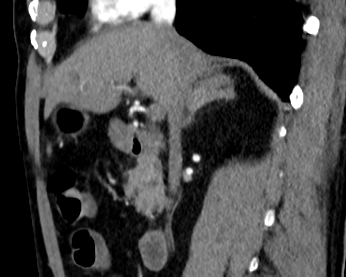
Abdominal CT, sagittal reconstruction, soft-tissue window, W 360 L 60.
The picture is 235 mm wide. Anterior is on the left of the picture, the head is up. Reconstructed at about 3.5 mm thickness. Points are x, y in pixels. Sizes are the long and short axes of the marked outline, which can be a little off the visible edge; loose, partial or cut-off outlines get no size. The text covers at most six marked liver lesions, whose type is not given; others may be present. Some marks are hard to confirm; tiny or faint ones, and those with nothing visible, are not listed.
Findings: This plane shows a hypoattenuating focal lesion in the liver, about 9 x 7 mm. It is too small to characterize. Position: (74, 77).
Impression: Hypoattenuating focal lesion in the liver, 9 mm on this plane.